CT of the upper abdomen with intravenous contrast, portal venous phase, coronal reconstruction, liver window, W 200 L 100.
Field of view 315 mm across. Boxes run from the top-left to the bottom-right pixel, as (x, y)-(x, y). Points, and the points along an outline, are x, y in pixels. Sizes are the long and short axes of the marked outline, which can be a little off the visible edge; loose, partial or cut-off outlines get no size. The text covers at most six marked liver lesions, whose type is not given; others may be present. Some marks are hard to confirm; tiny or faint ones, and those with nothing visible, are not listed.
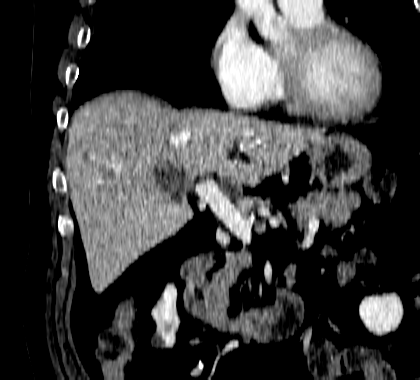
A hypoattenuating lesion is seen in the liver. Its attenuation is about 60 HU; the adjacent liver is about 115 HU. It shows heterogeneous contrast enhancement, from about 40 to 100 HU. It lies at (170, 175).